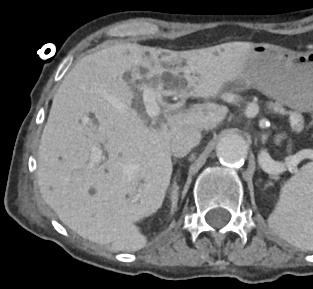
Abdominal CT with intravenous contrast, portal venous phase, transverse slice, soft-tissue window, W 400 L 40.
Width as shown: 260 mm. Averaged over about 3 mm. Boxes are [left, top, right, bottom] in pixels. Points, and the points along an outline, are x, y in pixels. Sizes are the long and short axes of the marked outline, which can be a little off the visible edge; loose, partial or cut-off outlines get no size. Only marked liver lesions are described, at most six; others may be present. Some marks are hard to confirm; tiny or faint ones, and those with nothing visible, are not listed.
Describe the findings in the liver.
This slice shows at least five marked liver lesions. (1) Large lobulated hypoattenuating lesion, in the liver, at (173, 81). (2) 7 mm hypoattenuating lesion in the right lobe, outline 91,187 93,187 96,190 95,193 92,195 88,191. (3) Hypoattenuating lesion, 4 mm, in the right liver lobe, within [58, 156, 62, 160]. (4) Hypoattenuating lesion, 4 mm, in the right liver lobe, outline 105,169 107,169 107,172 105,172 104,170. (5) 4 mm hypoattenuating focal lesion in the right liver lobe, outline 49,187 52,187 52,189 49,189. Lesions 2, 3, 4 and 5 are too small to characterize.
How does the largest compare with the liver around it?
Lesion 1 is hypoattenuating to the liver parenchyma by about 55 HU (45 versus 100 HU). It is partially enhancing, ranging from about 10 to 95 HU. It could be a cluster of lesions or two adjacent lesions that have merged.